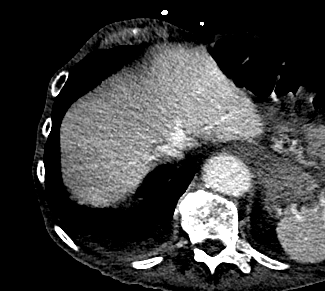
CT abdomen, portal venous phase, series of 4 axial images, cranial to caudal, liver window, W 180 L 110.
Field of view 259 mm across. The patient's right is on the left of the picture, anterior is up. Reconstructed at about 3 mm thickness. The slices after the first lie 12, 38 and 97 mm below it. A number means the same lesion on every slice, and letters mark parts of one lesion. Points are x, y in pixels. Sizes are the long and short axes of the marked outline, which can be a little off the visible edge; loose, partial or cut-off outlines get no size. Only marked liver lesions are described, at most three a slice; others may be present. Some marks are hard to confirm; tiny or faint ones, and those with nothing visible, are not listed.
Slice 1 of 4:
(1) This slice shows a hypoattenuating focal lesion in the left lobe, about 3 mm. At this size it is too small to characterize. It lies at (227, 112).
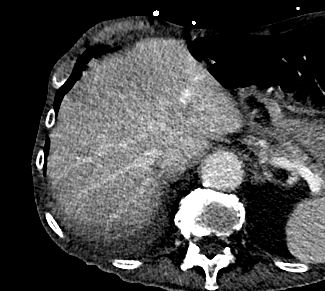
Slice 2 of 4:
No focal liver lesion is marked on this slice. Liver attenuation is about 120 HU.
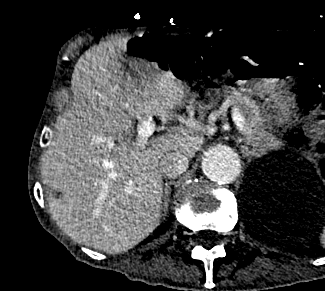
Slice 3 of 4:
(2) This slice shows a hypoattenuating lesion in the right hepatic lobe, posteriorly, about 8 x 6 mm. It is too small to characterize. It lies at (58, 195).
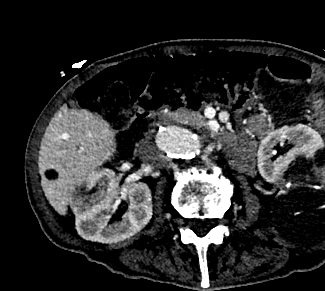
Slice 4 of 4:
(3) Rounded hypoattenuating lesion in the right liver lobe, about 11 x 10 mm. Its margin is well defined. It lies at (51, 174).
IMPRESSION: Three liver lesions are marked in the scan in both lobes. The largest has a longest axial diameter of 11 mm over all slices, spans 12 mm from top to bottom and holds about 0.6 mL.